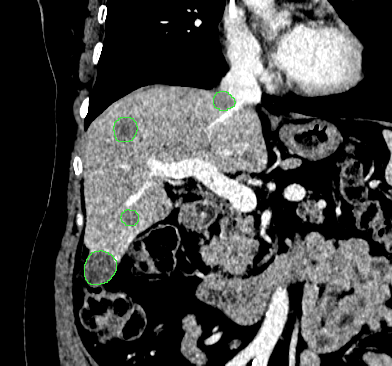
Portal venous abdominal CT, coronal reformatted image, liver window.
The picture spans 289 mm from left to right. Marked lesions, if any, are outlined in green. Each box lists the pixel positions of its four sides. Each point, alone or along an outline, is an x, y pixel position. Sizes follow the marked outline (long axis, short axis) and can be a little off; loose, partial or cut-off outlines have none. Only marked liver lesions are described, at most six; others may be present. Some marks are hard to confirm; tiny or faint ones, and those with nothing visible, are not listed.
Findings: This plane shows four marked liver lesions. (1) 2.6 x 2.2 cm poorly enhancing, hypoattenuating lesion in the right liver lobe, at (100, 266). (2) 1.9 x 1.7 cm rounded hypoattenuating, poorly enhancing focal lesion in the right lobe, at (125, 129). (3) 1.5 x 1.3 cm hypoattenuating focal lesion in the liver, at (222, 100). (4) Rounded hypoattenuating lesion, 1.2 x 1.1 cm, in the right liver lobe, at (129, 217). Lesion 1 is hypoattenuating to the liver parenchyma by about 45 HU (45 versus 90 HU).
Conclusion: Four liver lesions, the largest 2.6 cm on this plane. All are hypoattenuating to the liver.